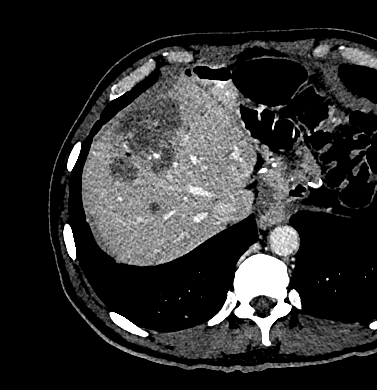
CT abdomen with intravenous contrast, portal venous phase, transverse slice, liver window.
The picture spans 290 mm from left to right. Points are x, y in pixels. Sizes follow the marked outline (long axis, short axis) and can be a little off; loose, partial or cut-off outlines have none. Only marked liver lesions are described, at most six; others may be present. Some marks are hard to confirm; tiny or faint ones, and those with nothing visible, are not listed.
- Findings: Two focal liver lesions are marked on this slice. (1) Lobulated hypoattenuating lesion, 77 x 55 mm overall, mainly in the right lobe, at (147, 132). (2) Hypoattenuating lesion, in the right hepatic lobe, at (154, 208). This slice passes near its lower end.
- Appearance: Lesion 1 is hypoattenuating to the liver parenchyma by about 50 HU (65 versus 115 HU). It could be a cluster of lesions or two adjacent lesions that have merged.
- Impression: Two liver lesions in the right lobe, the largest 7.7 cm on this slice.